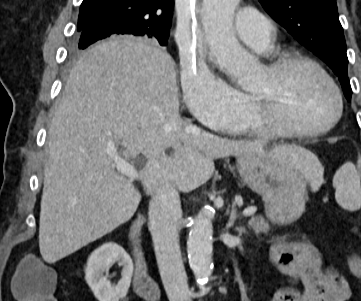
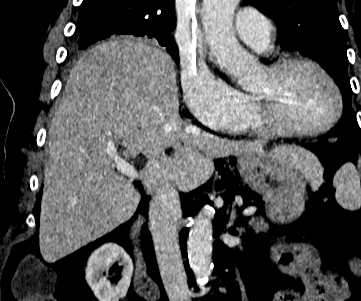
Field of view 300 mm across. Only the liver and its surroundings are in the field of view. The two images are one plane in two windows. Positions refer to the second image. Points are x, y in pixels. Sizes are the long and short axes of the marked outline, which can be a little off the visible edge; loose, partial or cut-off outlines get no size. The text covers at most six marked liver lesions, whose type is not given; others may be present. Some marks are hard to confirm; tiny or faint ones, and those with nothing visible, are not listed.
CT of the liver with intravenous contrast, portal venous phase, coronal reconstruction, soft-tissue window, then liver window.
FINDINGS: Three marked liver lesions are seen on this plane. (1) Oval hypoattenuating focal lesion, 14 by 11 mm, in the liver, at (140, 160). (2) 8 mm hypoattenuating focal lesion in the liver, at (169, 151). (3) Hypoattenuating lesion, in the left hepatic lobe, at (267, 148). At this size, lesion 2 is too small to characterize. Lesion 1 measures about 15 HU against about 90 HU in the liver around it. Its margin is well defined.
IMPRESSION: Multiple liver lesions, up to 1.4 cm here. All are hypoattenuating to the liver.